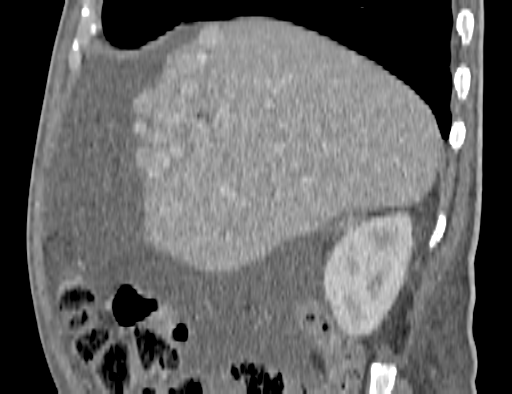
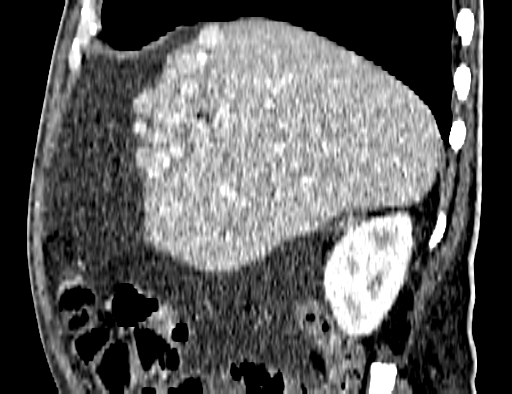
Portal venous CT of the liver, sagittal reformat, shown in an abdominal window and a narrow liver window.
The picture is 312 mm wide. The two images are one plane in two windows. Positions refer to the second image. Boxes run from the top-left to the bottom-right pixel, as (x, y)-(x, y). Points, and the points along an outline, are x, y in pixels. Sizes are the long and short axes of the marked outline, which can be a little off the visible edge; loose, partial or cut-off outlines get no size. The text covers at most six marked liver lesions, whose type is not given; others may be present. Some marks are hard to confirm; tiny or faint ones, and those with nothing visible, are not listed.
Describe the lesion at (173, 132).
Large heterogeneously enhancing mass lesion in the liver. It ranges from about 55 to 115 HU. It may consist of adjoining lesions.
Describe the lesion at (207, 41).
Hyperattenuating lesion in the right liver lobe. Its attenuation is about 110 HU; the adjacent liver is about 80 HU.